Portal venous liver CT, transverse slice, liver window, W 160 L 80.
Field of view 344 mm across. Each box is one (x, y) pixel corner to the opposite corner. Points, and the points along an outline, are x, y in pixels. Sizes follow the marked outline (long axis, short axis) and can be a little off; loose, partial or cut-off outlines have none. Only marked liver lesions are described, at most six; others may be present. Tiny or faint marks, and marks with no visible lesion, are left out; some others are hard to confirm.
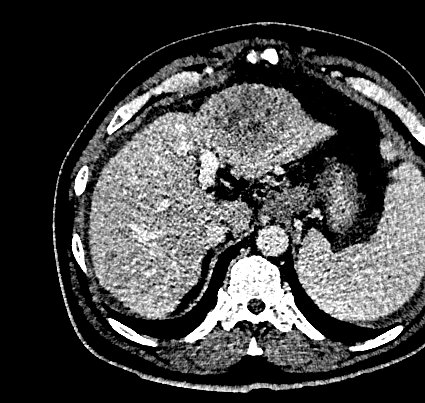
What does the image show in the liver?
There is a hypoattenuating lesion in the left liver lobe, subcapsular, measuring about 74 x 59 mm.
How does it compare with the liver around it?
It measures about 75 HU against about 105 HU in the liver around it.
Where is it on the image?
Position: (205, 83) to (295, 155).